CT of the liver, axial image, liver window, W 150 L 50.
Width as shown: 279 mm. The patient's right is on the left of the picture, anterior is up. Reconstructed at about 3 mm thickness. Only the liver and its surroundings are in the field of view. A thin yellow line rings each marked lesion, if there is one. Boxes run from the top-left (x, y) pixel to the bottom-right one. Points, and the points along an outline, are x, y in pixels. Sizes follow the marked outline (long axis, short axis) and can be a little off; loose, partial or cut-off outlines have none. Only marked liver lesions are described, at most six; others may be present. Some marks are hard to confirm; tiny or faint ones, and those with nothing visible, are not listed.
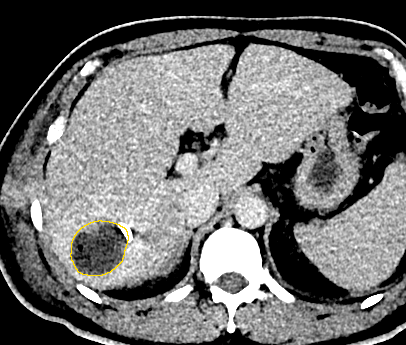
On this image: Hypoattenuating lesion in the right liver lobe, toward the back, about 43 x 35 mm. It measures about 20 HU against about 90 HU in the liver around it. Its attenuation is heterogeneous, from about -10 to 50 HU. It is well circumscribed. A markedly hyperattenuating focus of over 1000 HU lies within it at (123, 230).
Summary: Hypoattenuating lesion, 4.3 cm, in the right liver lobe.